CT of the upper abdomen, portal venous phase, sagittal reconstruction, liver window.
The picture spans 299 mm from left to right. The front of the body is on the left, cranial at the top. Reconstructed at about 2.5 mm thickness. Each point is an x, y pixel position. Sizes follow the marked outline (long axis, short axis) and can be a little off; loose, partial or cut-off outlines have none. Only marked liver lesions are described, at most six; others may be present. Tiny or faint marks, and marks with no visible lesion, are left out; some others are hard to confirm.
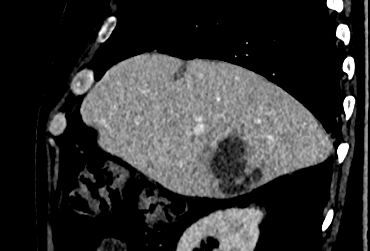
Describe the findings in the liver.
A hypoattenuating mass is seen in the right hepatic lobe, subcapsular; it measures about 52 by 45 mm on this plane.
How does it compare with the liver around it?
It is hypoattenuating to the liver parenchyma by about 60 HU (35 versus 95 HU). It is partially enhancing, ranging from about 20 to 75 HU.